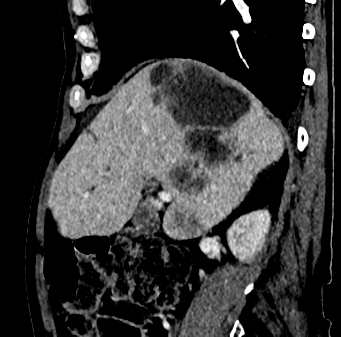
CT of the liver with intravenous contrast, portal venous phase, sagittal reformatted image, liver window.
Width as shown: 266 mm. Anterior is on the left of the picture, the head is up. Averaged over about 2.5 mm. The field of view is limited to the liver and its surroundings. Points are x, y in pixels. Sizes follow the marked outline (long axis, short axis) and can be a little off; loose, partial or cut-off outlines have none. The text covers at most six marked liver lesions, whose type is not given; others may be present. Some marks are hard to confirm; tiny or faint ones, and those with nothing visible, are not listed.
{"findings": "This plane shows two marked areas that join into one lesion outside it. (1a) Large poorly enhancing, hypoattenuating part mostly in the right hepatic lobe, at (200, 100). (1b) Ovoid hypoattenuating part, 2.1 x 1.3 cm, in the right hepatic lobe, at (190, 225).", "appearance": "Part 1a's attenuation is about 35 HU; the adjacent liver is about 90 HU. It could be a cluster of lesions or two adjacent lesions that have merged."}